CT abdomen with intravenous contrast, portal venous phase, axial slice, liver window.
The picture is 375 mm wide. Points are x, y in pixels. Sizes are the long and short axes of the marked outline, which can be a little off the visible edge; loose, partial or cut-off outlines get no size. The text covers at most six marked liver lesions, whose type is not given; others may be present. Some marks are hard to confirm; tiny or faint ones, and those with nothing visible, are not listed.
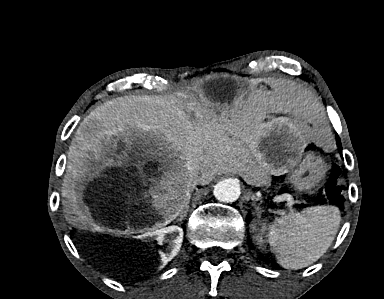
Description: This slice shows at least four marked liver lesions. (1) 117 x 100 mm hypoattenuating lesion mostly in the right hepatic lobe, at (134, 180). (2) 46 x 43 mm round hypoattenuating lesion in the left lobe, at (280, 147). (3) Poorly enhancing, hypoattenuating lesion, in the left liver lobe, at (217, 89). This slice passes near its upper end. (4) Hypoattenuating lesion, in the left liver lobe, at (193, 116). It is larger on the slices above. Lesion 1 measures about 55 HU against about 100 HU in the liver around it. It enhances only in part, measuring from about 15 to 90 HU.
IMPRESSION: Multiple liver lesions in both lobes, up to 11.7 cm here. All are hypoattenuating to the liver.